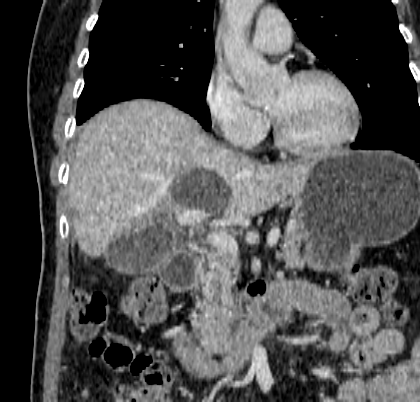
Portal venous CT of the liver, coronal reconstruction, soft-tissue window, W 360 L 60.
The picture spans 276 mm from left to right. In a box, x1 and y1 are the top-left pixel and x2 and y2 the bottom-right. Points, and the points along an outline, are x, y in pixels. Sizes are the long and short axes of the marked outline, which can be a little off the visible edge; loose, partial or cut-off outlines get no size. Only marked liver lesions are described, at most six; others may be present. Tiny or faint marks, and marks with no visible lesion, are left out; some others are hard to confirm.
On this image: This plane shows a hypoattenuating lesion in the liver, about 4.0 x 3.0 cm. It is hypoattenuating to the liver parenchyma by about 95 HU (15 versus 110 HU). It is well circumscribed. Its edge follows 184,168 204,168 205,171 214,171 215,174 218,174 230,189 229,200 225,209 211,215 210,212 202,212 201,209 180,209 179,206 172,203 170,197 172,183.
Conclusion: Hypoattenuating lesion, 4.0 cm, in the liver.